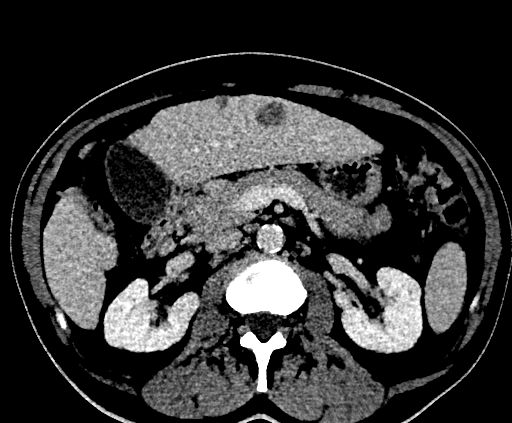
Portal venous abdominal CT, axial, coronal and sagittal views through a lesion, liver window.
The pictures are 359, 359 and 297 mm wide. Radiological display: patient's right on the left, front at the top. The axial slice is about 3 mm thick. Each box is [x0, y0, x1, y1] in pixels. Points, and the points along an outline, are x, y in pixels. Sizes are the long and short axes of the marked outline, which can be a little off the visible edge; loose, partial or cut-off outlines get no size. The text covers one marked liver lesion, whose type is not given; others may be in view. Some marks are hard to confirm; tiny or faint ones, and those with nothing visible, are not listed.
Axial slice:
There is a round poorly enhancing, hypoattenuating focal lesion in the left lobe, measuring about 21 x 19 mm. It measures about 55 HU against about 100 HU in the liver around it. Its bounding box is [257, 101, 285, 127].
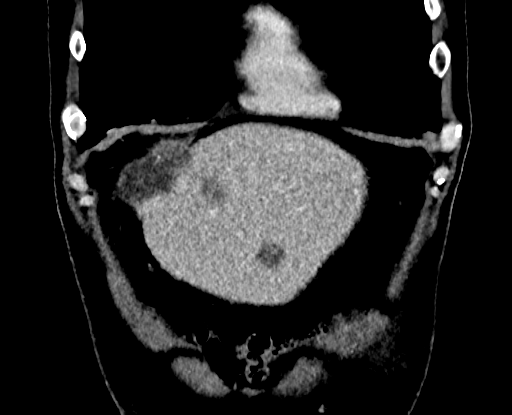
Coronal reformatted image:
21 x 19 mm. Its bounding box is [257, 242, 285, 269].
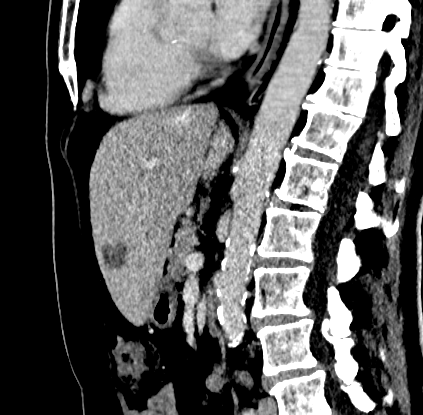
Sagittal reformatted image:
22 x 20 mm. Position: [101, 242, 127, 269].
Impression: The lesion is 2.0 x 2.0 x 1.9 cm in extent (transverse x anteroposterior x craniocaudal), about 4.1 mL.